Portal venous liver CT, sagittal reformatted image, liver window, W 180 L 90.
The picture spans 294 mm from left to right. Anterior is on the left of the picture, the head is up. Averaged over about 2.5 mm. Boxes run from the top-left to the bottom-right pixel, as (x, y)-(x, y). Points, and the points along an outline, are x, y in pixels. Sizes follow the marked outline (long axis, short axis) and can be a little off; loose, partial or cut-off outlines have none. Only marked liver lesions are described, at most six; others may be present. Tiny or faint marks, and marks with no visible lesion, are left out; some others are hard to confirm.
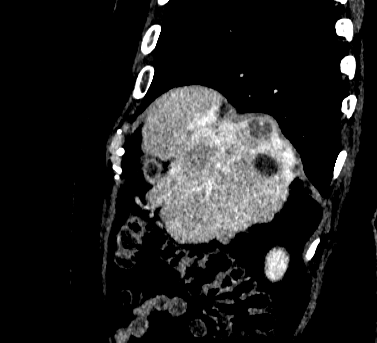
{"findings": "This plane shows three marked areas, which belong to two liver lesions. (1) 2.7 x 2.2 cm hypoattenuating lesion in the right hepatic lobe, within (184, 141)-(213, 171). (2a) 2.1 x 2.0 cm rounded hypoattenuating part in the right hepatic lobe, posteriorly, within (248, 117)-(271, 140). (2b) 2.1 x 1.6 cm oval hypoattenuating part in the right lobe, posteriorly, within (254, 154)-(277, 176).", "appearance": "Lesion 1's attenuation is about 90 HU; the adjacent liver is about 120 HU.", "impression": "Multiple liver lesions in the right lobe, up to 2.7 cm here. All are hypoattenuating to the liver."}